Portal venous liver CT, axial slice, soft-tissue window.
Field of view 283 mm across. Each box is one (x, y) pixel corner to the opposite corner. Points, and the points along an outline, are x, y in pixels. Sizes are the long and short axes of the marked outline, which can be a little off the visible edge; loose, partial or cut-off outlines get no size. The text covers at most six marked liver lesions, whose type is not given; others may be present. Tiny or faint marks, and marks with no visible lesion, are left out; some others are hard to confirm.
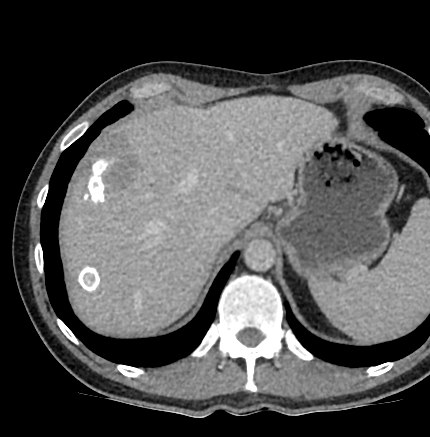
Two marked liver lesions are seen on this slice. (1) 4.9 x 3.3 cm heterogeneous mass lesion mainly in the right lobe, within (88, 132) to (139, 203). (2) Rounded hyperattenuating focal lesion, 1.4 x 1.3 cm, in the right liver lobe, within (80, 270) to (98, 289). A markedly hyperattenuating focus of over 500 HU lies within lesion 1 at (95, 192).